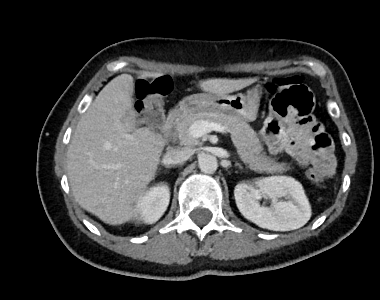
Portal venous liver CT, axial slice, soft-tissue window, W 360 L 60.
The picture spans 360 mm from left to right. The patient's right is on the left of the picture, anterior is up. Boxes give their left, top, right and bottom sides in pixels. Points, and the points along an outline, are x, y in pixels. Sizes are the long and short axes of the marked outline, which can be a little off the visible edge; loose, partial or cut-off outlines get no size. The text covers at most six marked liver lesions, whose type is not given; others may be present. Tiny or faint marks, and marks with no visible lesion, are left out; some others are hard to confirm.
On this image: Hypoattenuating lesion in the right hepatic lobe, toward the front. Location on the image: (128, 113).
Impression: Hypoattenuating lesion in the right hepatic lobe on this slice.